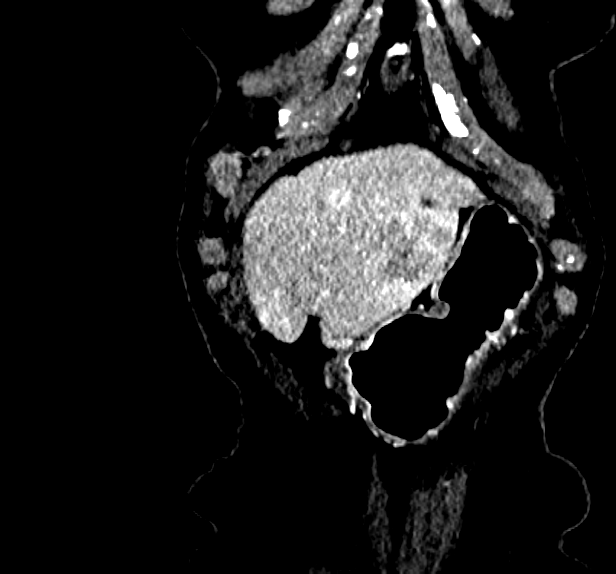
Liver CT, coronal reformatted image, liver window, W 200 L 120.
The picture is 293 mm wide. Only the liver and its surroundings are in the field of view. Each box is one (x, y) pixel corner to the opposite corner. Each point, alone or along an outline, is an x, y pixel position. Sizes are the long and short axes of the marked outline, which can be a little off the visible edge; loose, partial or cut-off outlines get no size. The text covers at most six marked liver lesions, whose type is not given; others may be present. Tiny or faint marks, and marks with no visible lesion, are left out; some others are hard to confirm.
Description: There are three marked areas on this plane; they are parts of two liver lesions. (1a) Heterogeneous part, in the left liver lobe, at (409, 257). (2) Hyperattenuating lesion, in the left lobe, at (337, 199). (1b) Hypoattenuating part, 4 mm, in the left lobe, within (423, 198) to (430, 205). Part 1a is heterogeneous, ranging from about 105 to 195 HU.
Impression: Multiple liver lesions in the left lobe.